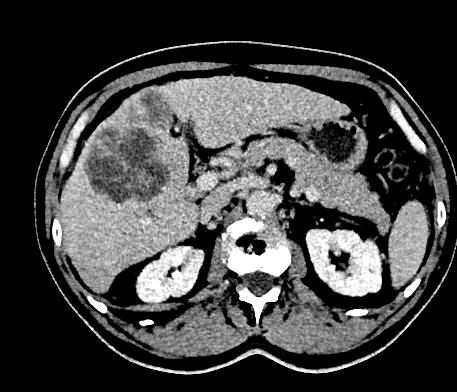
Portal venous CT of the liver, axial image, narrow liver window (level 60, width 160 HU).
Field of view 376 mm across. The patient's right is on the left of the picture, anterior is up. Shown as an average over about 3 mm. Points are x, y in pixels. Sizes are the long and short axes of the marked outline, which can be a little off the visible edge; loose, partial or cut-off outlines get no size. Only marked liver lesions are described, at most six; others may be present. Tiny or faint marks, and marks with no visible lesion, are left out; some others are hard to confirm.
One marked liver lesion appears as two separate parts on this slice. (1a) Large rounded poorly enhancing, hypoattenuating part in the right lobe, at (121, 165). It is larger on the slices above. (1b) Oval hypoattenuating, poorly enhancing part, in the liver, at (158, 114). It is larger on the slices above. Part 1a's attenuation is about 40 HU; the adjacent liver is about 85 HU.